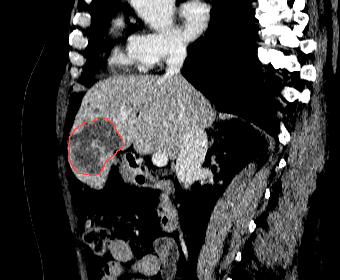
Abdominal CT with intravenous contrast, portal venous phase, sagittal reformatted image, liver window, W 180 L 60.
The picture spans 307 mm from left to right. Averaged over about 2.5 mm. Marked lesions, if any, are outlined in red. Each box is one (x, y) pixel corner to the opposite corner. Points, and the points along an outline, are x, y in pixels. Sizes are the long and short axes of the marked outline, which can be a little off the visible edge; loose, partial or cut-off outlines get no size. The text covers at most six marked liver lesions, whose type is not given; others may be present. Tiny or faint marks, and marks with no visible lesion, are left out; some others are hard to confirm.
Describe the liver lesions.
There is an ovoid hypoattenuating mass lesion in the left hepatic lobe, subcapsular, measuring about 5.4 x 4.2 cm.
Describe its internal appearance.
Its attenuation is about 30 HU; the adjacent liver is about 80 HU.